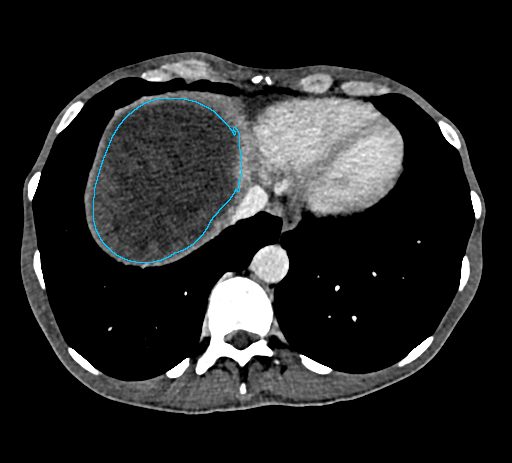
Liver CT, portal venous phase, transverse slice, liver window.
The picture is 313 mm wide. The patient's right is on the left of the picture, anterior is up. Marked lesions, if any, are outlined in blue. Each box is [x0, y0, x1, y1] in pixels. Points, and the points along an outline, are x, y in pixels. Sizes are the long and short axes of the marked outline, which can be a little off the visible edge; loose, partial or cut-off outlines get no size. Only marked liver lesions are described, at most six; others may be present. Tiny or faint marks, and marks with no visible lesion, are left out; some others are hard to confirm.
Findings: Poorly enhancing, hypoattenuating lesion in the liver, about 10.6 x 8.2 cm. It measures about 35 HU against about 90 HU in the liver around it.
Conclusion: Poorly enhancing, hypoattenuating lesion, 10.6 cm, in the liver.